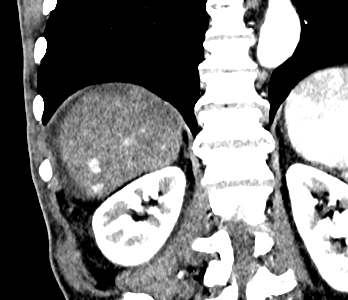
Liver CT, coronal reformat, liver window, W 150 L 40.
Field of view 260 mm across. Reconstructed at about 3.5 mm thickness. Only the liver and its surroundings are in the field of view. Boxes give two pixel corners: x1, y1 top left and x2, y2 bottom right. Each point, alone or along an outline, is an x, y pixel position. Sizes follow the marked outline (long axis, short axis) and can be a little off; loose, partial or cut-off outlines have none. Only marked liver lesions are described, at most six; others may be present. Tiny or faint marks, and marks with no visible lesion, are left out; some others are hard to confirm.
Description: At least two marked liver lesions are seen on this plane. (1) 14 x 10 mm oval hyperattenuating focal lesion in the right lobe, outline 90,159 98,159 98,163 101,165 101,173 89,172 88,160. (2) 8 x 4 mm hyperattenuating lesion in the right lobe, outline 94,185 104,185 100,186 101,189 92,189 91,186. Lesion 1 is hyperattenuating to the liver parenchyma by about 60 HU (110 versus 50 HU).
Conclusion: Multiple liver lesions in the right lobe, up to 1.4 cm here.